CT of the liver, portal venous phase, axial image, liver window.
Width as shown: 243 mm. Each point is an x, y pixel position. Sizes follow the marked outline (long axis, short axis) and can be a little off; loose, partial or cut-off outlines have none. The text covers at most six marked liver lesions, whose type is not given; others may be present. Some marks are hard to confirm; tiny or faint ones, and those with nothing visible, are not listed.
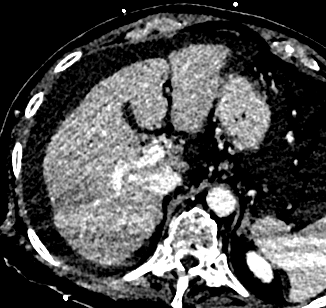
There is an oval hypoattenuating focal lesion in the right liver lobe, measuring about 26 by 15 mm. It measures about 95 HU against about 115 HU in the liver around it. Position: (74, 197).